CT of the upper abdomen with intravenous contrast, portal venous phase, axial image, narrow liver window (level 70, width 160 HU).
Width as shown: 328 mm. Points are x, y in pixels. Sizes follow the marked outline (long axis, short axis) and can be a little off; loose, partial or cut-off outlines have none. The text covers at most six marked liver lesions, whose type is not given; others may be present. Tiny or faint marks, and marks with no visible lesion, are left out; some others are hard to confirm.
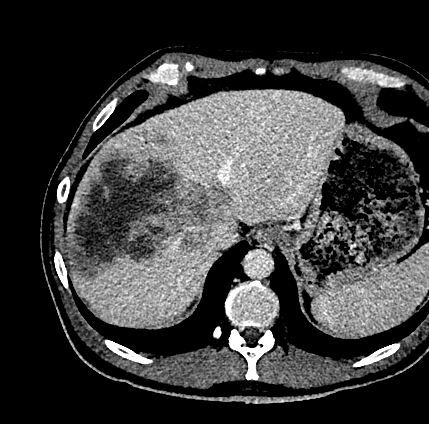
{"findings": "This slice shows two marked liver lesions. (1) Hypoattenuating lesion mainly in the right lobe, 134 by 86 mm overall, at (132, 207). (2) 10 by 7 mm ovoid hypoattenuating lesion in the liver, at (160, 139).", "appearance": "Lesion 1 measures about 40 HU against about 90 HU in the liver around it. It enhances only in part, measuring from about 10 to 80 HU. It may consist of adjoining lesions.", "impression": "Two liver lesions, the largest 13.4 cm on this slice."}